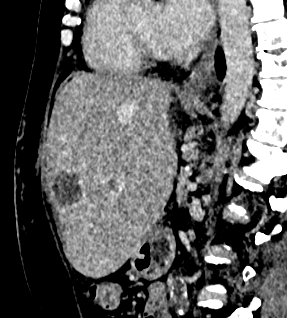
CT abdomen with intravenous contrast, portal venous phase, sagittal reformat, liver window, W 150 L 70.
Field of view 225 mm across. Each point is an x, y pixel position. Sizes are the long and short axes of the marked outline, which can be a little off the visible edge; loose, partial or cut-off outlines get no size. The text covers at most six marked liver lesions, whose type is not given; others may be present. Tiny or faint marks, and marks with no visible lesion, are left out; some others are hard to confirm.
This plane shows two marked liver lesions. (1) 28 by 26 mm round poorly enhancing, hypoattenuating lesion in the liver, at (65, 189). (2) Hypoattenuating lesion in the liver, at (111, 184). Only its margin lies in this plane. Lesion 1 measures about 40 HU against about 80 HU in the liver around it.